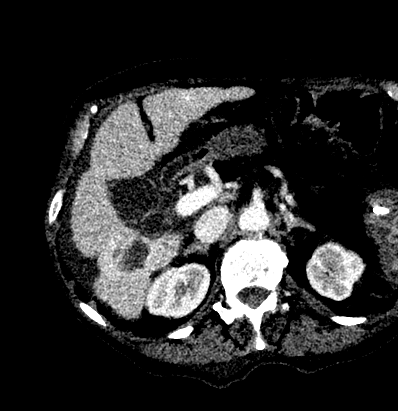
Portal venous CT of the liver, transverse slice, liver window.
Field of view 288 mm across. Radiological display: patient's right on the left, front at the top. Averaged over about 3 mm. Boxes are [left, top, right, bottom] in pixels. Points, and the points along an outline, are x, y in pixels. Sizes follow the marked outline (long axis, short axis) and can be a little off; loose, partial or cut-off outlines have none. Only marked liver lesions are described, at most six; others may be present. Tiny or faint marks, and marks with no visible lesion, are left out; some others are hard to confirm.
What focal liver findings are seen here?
Hypoattenuating focal lesion in the right liver lobe, about 27 x 20 mm.
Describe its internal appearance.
It is hypoattenuating to the liver parenchyma by about 70 HU (45 versus 115 HU). It is partially enhancing, ranging from about 25 to 100 HU.
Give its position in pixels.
Its edge follows 135,240 143,241 148,246 148,253 142,267 131,271 124,271 119,268 116,260 113,257 114,250 120,245 128,244.